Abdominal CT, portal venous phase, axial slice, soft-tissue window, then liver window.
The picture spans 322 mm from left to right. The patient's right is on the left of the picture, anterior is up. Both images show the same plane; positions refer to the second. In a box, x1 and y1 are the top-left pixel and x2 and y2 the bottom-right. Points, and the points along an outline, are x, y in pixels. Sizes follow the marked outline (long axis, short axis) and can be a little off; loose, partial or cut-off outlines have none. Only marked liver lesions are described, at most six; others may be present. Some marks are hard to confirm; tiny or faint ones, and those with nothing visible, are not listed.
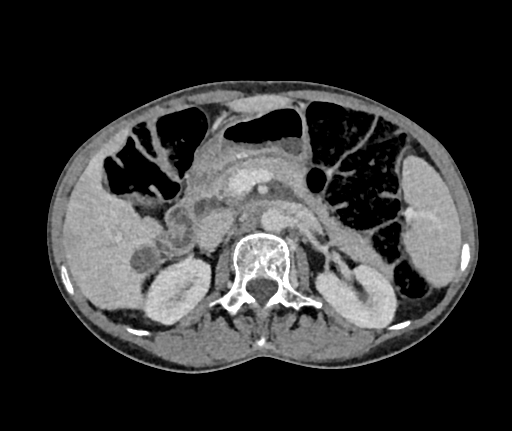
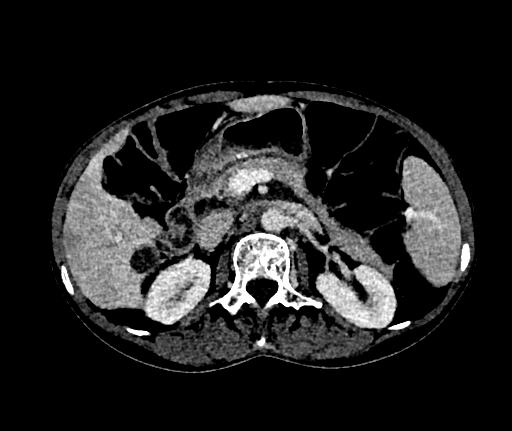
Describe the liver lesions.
There is a rounded hypoattenuating focal lesion in the right liver lobe, measuring about 18 by 15 mm.
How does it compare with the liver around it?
It measures about 25 HU against about 120 HU in the liver around it. It is well circumscribed.
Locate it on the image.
Location on the image: x1=130 y1=246 x2=155 y2=272.